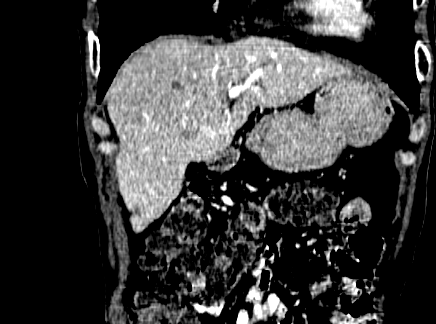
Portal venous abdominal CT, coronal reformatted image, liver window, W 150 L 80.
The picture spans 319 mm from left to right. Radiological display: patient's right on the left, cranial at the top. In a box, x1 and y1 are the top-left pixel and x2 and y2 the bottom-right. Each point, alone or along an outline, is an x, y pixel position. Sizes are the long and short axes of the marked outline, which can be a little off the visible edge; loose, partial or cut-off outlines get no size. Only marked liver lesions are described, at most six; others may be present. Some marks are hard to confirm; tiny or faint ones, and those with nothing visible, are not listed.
Findings: Two marked liver lesions are seen on this plane. (1) Hypoattenuating lesion in the right lobe, at (135, 209). (2) 0.6 cm hypoattenuating lesion in the liver, outline 173,82 178,82 179,87 173,87. Lesion 2 is too small to characterize.
IMPRESSION: Multiple liver lesions.